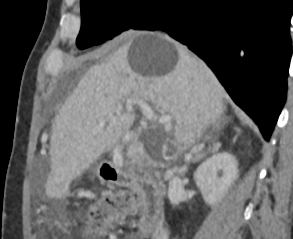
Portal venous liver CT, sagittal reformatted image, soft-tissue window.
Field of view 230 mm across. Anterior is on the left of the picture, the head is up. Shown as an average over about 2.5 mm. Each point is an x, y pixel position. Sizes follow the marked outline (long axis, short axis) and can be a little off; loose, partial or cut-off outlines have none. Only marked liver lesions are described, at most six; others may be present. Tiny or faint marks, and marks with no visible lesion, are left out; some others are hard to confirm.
FINDINGS: Hypoattenuating lesion in the liver, about 39 by 35 mm. It measures about 10 HU against about 95 HU in the liver around it. It is well circumscribed.
Summary: Hypoattenuating lesion, 3.9 cm, in the liver.